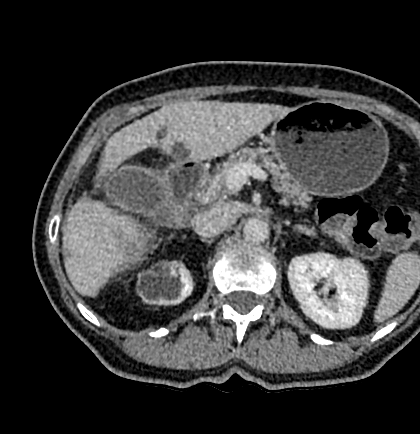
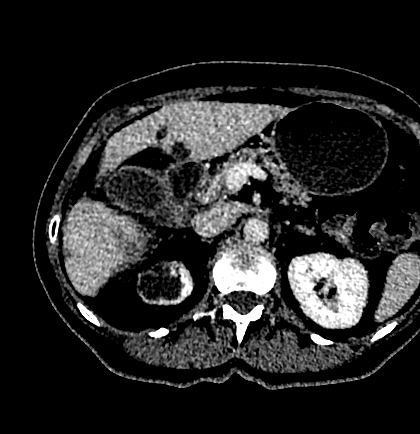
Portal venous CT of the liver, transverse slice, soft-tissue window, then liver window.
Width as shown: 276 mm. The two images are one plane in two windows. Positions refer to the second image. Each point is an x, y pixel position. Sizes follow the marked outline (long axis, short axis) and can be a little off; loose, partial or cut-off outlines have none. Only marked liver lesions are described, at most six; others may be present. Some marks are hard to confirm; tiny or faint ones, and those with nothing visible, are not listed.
- Findings: A rounded hypoattenuating lesion is seen in the liver, abutting the liver capsule; it measures about 13 by 11 mm on this slice.
- Appearance: Its attenuation is about 15 HU; the adjacent liver is about 105 HU. It is well circumscribed.
- Position: (179, 151).
- Impression: Rounded hypoattenuating lesion in the liver, 1.3 cm on this slice.